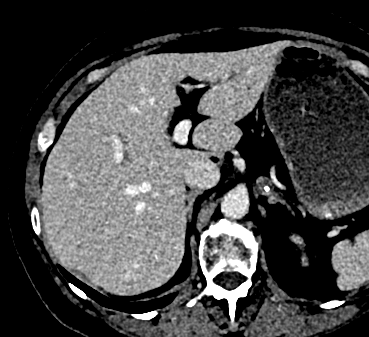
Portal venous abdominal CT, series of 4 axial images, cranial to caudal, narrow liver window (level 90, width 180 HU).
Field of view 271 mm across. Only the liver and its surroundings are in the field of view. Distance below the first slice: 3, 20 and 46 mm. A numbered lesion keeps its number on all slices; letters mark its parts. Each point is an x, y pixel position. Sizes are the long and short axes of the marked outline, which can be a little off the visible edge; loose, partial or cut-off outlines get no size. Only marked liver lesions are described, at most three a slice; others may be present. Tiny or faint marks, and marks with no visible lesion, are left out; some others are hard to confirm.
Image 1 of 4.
(1) This slice shows a hypoattenuating lesion in the left hepatic lobe, about 0.4 cm. At this size it is too small to characterize. It lies at (248, 88).
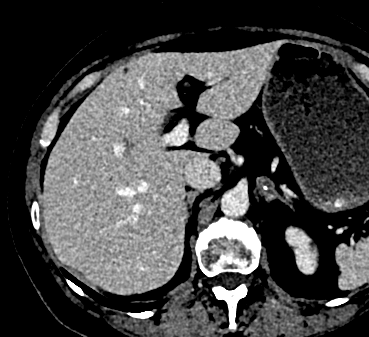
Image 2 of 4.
(2) Hypoattenuating lesion in the liver, about 0.5 cm. It is too small to characterize. Position: (125, 70).
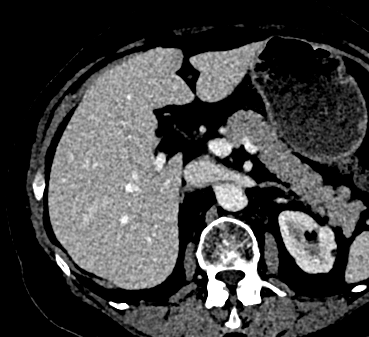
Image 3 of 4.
No marked lesion here. Liver attenuation is about 110 HU.
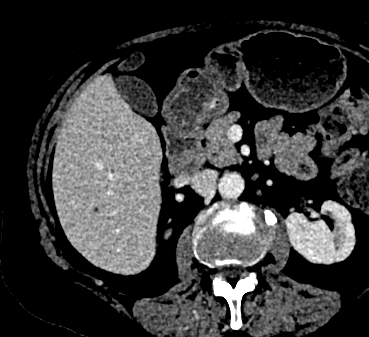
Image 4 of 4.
(3) There is a hypoattenuating lesion in the right lobe, measuring about 0.4 cm. At this size it is too small to characterize. Location on the image: (95, 209).
Impression: The scan holds three marked liver lesions in both lobes.